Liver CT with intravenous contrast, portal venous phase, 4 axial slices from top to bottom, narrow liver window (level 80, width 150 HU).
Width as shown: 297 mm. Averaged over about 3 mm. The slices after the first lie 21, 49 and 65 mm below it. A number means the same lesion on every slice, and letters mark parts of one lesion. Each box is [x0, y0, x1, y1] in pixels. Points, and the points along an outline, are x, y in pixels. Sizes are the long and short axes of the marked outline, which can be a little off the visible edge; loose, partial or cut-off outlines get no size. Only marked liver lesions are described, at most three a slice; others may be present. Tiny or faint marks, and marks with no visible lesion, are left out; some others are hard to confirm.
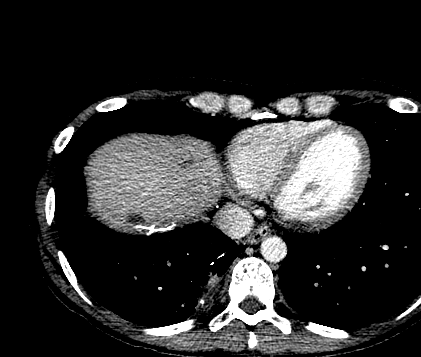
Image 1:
Two focal liver lesions are marked on this slice. (1) 1.2 x 0.8 cm ovoid hypoattenuating lesion in the liver, within [127, 214, 143, 225]. (2) Hypoattenuating focal lesion in the liver, at (188, 162). This slice passes near its upper end. Lesion 1 is hypoattenuating to the liver parenchyma by about 50 HU (35 versus 85 HU).
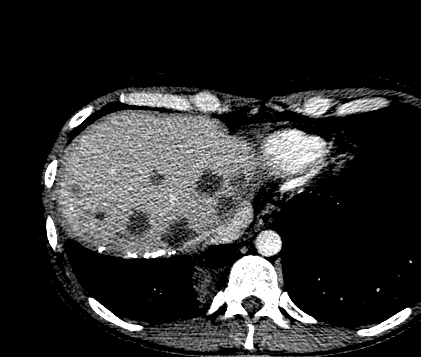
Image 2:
Six marked liver lesions are seen on this slice. (3) Lobulated hypoattenuating, poorly enhancing mass in the liver, 3.8 x 2.0 cm overall, outline 206,171 221,176 224,181 224,188 222,192 235,195 238,198 239,206 232,217 228,219 222,219 216,211 216,197 201,193 197,190 197,182 199,177. (4) Poorly enhancing, hypoattenuating lesion, 2.3 x 1.9 cm, in the liver, within [163, 218, 194, 248]. (5) Lobulated hypoattenuating, poorly enhancing lesion in the liver, at (138, 224). It is larger on the slices below. Lesion 3's attenuation is about 45 HU; the adjacent liver is about 90 HU. It may consist of adjoining lesions.
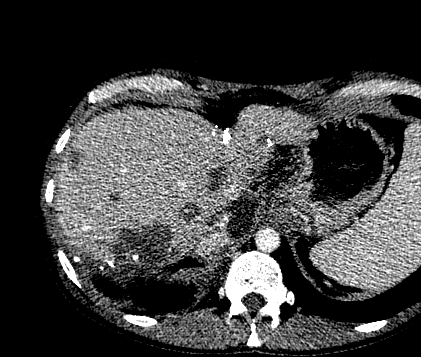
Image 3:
Five marked liver lesions are seen on this slice. (5) Hypoattenuating, poorly enhancing mass, 4.4 x 2.9 cm, in the liver, within [110, 225, 171, 265]. (3) 1.9 x 1.5 cm poorly enhancing, hypoattenuating lesion in the liver, within [208, 167, 228, 191]. (6) Hypoattenuating, poorly enhancing lesion, 1.4 x 1.3 cm, in the liver, within [181, 203, 199, 221]. Lesion 5's attenuation is about 40 HU; the adjacent liver is about 85 HU.
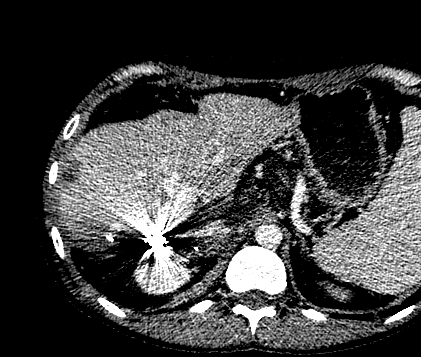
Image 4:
(7) An ovoid hypoattenuating, poorly enhancing focal lesion is seen in the liver; it measures about 1.8 x 1.2 cm on this slice. Its attenuation is about 50 HU; the adjacent liver is about 90 HU. Location on the image: [60, 160, 79, 183].
IMPRESSION: The scan holds more than 15 marked liver lesions.